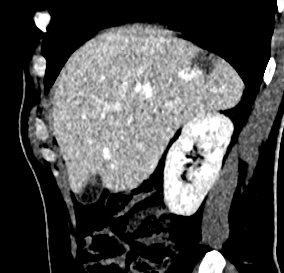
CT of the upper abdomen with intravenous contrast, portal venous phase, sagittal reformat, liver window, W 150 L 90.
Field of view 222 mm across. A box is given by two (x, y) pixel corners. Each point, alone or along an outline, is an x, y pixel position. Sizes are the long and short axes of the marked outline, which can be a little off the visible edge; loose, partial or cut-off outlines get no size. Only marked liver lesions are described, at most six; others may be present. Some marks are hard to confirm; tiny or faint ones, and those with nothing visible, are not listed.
Round hypoattenuating lesion in the right hepatic lobe, posteriorly, about 2.0 x 1.9 cm. Its attenuation is about 60 HU; the adjacent liver is about 115 HU. Its bounding box is (191, 52)-(213, 76).